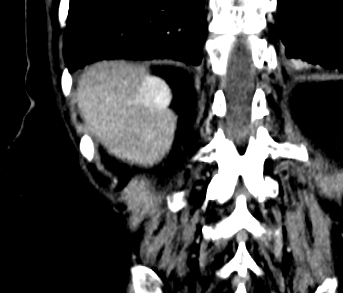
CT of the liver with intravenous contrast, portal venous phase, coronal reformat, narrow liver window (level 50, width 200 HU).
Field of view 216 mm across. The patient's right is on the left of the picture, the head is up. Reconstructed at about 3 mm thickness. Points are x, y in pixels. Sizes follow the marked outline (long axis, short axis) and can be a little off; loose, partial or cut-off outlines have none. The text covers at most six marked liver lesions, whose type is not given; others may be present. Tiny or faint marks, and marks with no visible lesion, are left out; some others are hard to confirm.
{"findings": "Round hyperattenuating focal lesion in the right lobe, about 2.4 x 2.0 cm.", "appearance": "It measures about 115 HU against about 70 HU in the liver around it.", "impression": "Round hyperattenuating focal lesion, 2.4 cm, in the right lobe."}